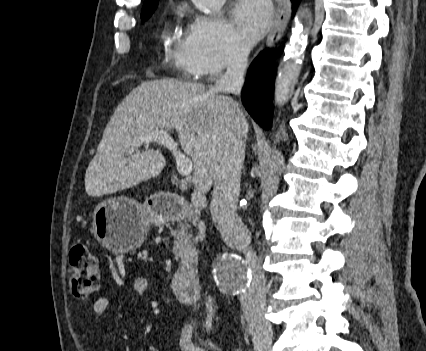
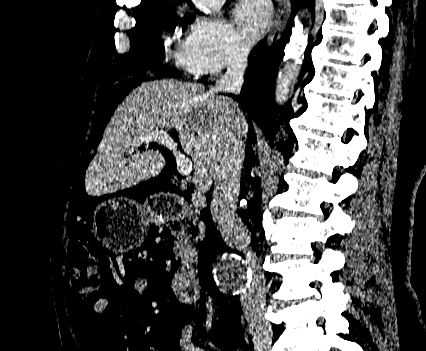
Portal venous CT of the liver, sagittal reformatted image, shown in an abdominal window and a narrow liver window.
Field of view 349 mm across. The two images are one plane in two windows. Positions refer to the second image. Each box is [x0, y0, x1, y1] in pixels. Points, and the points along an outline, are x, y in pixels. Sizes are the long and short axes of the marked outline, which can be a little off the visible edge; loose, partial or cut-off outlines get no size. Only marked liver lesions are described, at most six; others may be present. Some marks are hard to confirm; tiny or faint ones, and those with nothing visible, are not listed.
FINDINGS: There is a rounded hypoattenuating focal lesion in the left liver lobe, measuring about 27 x 24 mm. It measures about 65 HU against about 95 HU in the liver around it. Outline: 196,106 205,106 209,108 214,117 214,122 211,129 199,137 192,136 191,134 186,132 183,126 186,113 192,107.
Impression: Rounded hypoattenuating focal lesion in the left liver lobe, 2.7 cm on this plane.